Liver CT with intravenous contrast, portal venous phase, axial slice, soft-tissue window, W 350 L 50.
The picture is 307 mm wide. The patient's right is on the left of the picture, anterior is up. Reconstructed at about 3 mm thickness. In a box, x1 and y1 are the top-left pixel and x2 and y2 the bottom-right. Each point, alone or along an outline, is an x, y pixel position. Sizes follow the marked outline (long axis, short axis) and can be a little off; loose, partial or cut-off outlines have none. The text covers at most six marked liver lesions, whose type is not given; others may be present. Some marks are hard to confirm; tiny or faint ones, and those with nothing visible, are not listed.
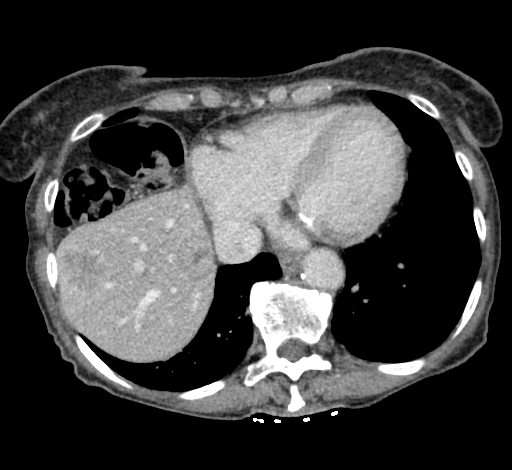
Findings: This slice shows two marked liver lesions. (1) 2.6 x 2.1 cm hypoattenuating focal lesion in the right hepatic lobe, outline 82,252 87,252 95,256 102,267 102,274 97,284 92,288 79,287 71,282 69,273 65,269 62,261 63,257 68,253. (2) Hypoattenuating focal lesion, in the right lobe, at (195, 257). Lesion 1 measures about 85 HU against about 110 HU in the liver around it.
Summary: Two liver lesions in the right lobe on this slice.